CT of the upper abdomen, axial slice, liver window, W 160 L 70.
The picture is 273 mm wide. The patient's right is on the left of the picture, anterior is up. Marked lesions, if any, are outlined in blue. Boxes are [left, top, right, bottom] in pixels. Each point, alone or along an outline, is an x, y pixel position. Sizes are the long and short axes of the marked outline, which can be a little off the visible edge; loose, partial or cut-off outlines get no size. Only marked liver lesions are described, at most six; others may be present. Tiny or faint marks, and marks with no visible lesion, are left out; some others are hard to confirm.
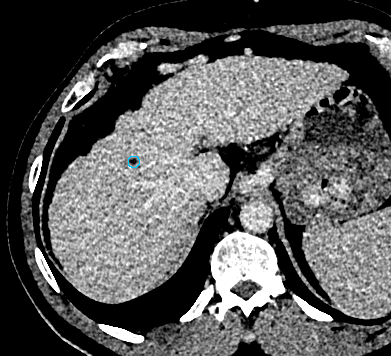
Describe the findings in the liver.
There is a hypoattenuating lesion in the right lobe, measuring about 0.8 cm. It is too small to characterize.